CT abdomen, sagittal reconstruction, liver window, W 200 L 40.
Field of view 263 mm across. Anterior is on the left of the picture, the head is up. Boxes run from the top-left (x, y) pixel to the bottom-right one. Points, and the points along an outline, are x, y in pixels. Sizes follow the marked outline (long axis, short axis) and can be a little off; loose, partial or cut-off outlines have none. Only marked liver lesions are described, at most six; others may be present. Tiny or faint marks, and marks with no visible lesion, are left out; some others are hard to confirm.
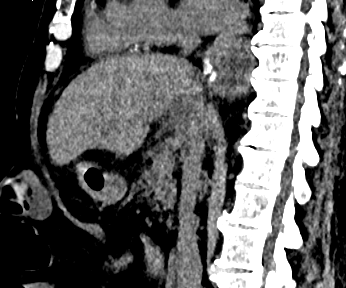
A lesion is seen in the liver; it measures about 2.4 x 1.8 cm on this plane. Its outline runs through 178,95 184,95 191,101 193,105 193,112 190,120 183,125 174,124 170,119 172,100 175,96.